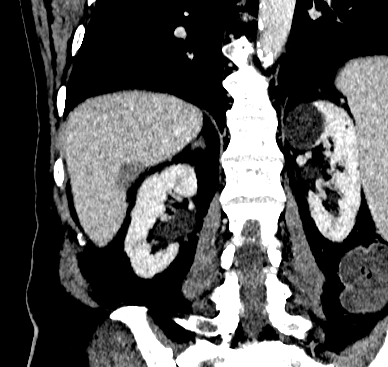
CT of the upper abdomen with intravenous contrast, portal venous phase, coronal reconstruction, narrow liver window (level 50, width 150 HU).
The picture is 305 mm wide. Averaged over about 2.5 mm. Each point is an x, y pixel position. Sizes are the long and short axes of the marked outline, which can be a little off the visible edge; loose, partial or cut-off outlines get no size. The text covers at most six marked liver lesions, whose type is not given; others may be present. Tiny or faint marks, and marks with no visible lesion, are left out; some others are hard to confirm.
FINDINGS: Hypoattenuating, poorly enhancing focal lesion in the right hepatic lobe, abutting the liver capsule, about 23 by 16 mm. Its attenuation is about 40 HU; the adjacent liver is about 75 HU.
Conclusion: Hypoattenuating, poorly enhancing focal lesion, 2.3 cm, in the right hepatic lobe.